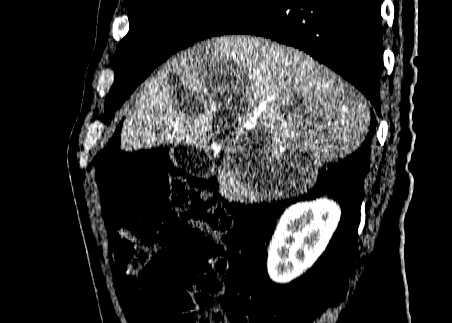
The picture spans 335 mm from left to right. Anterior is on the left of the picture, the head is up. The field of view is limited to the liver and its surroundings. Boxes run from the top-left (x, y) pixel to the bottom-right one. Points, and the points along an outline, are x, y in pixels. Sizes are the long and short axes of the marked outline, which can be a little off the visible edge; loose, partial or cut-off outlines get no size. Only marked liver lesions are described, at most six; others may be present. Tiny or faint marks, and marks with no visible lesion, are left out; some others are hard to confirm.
Portal venous abdominal CT, sagittal reformat, liver window.
Description: This plane shows three marked areas, which belong to two liver lesions. (1a) Large hypoattenuating, poorly enhancing part, in the right liver lobe, at (225, 94). (1b) Poorly enhancing, hypoattenuating part, 24 x 14 mm, in the right lobe, posteriorly, within (280, 91) to (306, 118). (2) Hypoattenuating lesion, in the liver, at (156, 129). Only its margin lies in this plane. Part 1a's attenuation is about 50 HU; the adjacent liver is about 90 HU. It could be a cluster of lesions or two adjacent lesions that have merged.
IMPRESSION: Multiple liver lesions. All are hypoattenuating to the liver.